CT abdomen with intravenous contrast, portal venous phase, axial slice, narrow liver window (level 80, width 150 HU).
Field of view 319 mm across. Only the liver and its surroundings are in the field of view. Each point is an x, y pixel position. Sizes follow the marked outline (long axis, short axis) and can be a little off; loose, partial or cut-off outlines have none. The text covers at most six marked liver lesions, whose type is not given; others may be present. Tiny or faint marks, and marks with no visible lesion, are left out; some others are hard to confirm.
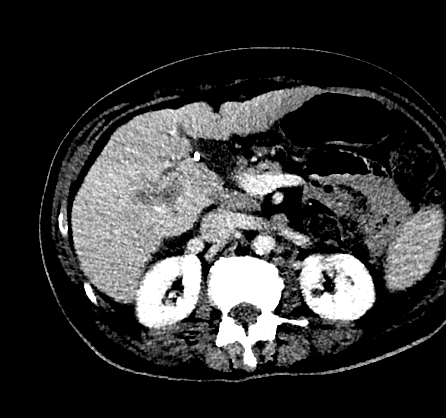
On this image: This slice shows a hypoattenuating mass lesion mostly in the right hepatic lobe, about 36 x 18 mm. It measures about 80 HU against about 110 HU in the liver around it.
IMPRESSION: Hypoattenuating mass lesion, 3.6 cm, mostly in the right hepatic lobe.